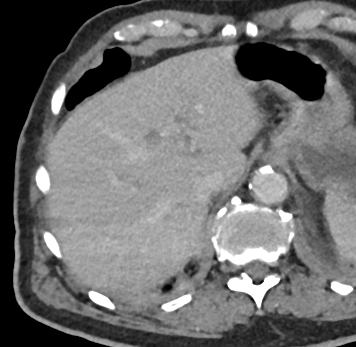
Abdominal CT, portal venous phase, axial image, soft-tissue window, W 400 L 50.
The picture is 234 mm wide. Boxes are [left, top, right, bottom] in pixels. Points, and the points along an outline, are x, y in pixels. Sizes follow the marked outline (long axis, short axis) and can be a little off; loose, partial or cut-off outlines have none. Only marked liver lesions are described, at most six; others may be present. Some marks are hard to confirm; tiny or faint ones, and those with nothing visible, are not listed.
There is a poorly enhancing, hypoattenuating lesion in the right hepatic lobe. This slice passes near its upper end. It measures about 55 HU against about 100 HU in the liver around it. Location on the image: (152, 136).